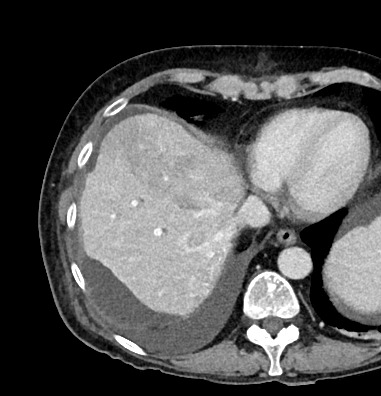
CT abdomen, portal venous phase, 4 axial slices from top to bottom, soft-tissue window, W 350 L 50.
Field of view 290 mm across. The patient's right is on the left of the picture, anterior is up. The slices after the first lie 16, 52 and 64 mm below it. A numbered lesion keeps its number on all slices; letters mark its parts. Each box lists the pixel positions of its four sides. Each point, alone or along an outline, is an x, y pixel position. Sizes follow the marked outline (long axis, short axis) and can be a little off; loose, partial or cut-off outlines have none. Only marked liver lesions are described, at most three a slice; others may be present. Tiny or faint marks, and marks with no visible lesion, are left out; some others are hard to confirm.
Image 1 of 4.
Two marked liver lesions are seen on this slice. (1) Large faintly hypoattenuating mass, mainly in the right lobe, at (147, 150). (2) Hypoattenuating lesion in the right liver lobe, at (192, 241). It is larger on the slices below. Lesion 1 measures about 110 HU against about 125 HU in the liver around it.
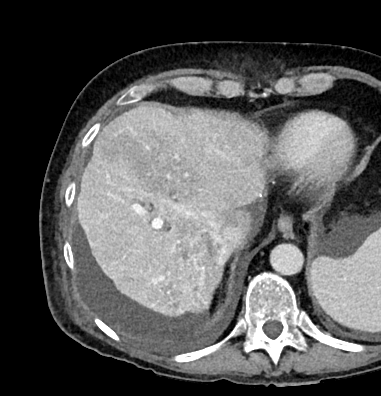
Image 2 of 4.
Two marked liver lesions are seen on this slice. (1) Large hypoattenuating mass lesion, mainly in the right lobe, at (147, 159). (2) Slightly hypoattenuating lesion, mainly in the right lobe, at (202, 250). Lesion 1 measures about 105 HU against about 125 HU in the liver around it.
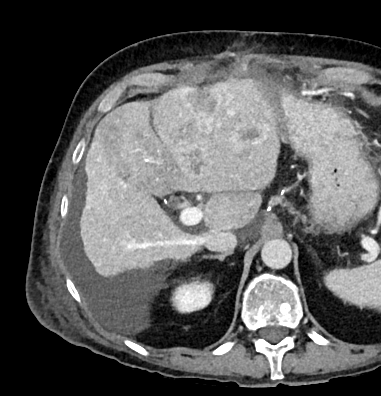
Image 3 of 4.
At least four marked liver lesions are seen on this slice. (1) Hypoattenuating lesion, mostly in the right hepatic lobe, at (154, 180). It is larger on the slices above. (3) 2.4 x 1.9 cm hypoattenuating focal lesion mostly in the left hepatic lobe, within left=186, top=87, right=216, bottom=112. (4) 1.6 x 1.3 cm hypoattenuating focal lesion in the left lobe, within left=239, top=125, right=259, bottom=141. Lesion 1's attenuation is about 95 HU; the adjacent liver is about 115 HU.
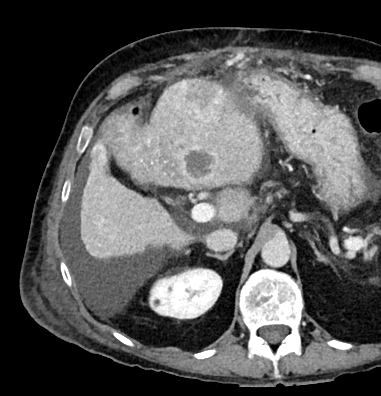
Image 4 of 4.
Two marked liver lesions are seen on this slice. (5) 2.2 x 2.1 cm poorly enhancing, hypoattenuating lesion in the liver, within left=185, top=151, right=212, bottom=177. (3) Hypoattenuating focal lesion, 2.1 x 1.7 cm, mainly in the left lobe, within left=186, top=85, right=213, bottom=107. Lesion 5's attenuation is about 50 HU; the adjacent liver is about 120 HU. Its margin is well defined.
Conclusion: Five marked liver lesions are seen on these slices in both lobes.